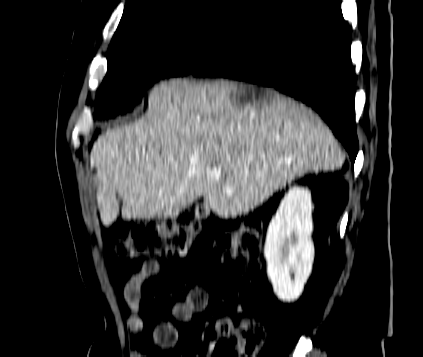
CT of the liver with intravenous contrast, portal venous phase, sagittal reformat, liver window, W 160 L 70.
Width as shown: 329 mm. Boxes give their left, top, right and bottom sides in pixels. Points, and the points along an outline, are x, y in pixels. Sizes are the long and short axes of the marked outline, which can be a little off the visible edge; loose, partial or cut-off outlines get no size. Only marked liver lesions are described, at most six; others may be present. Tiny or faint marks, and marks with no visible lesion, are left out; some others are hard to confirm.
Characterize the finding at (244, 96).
Hypoattenuating, poorly enhancing lesion in the right liver lobe, subcapsular. It measures about 45 HU against about 85 HU in the liver around it.
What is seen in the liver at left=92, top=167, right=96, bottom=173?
Hypoattenuating lesion in the right lobe, toward the front, about 0.6 x 0.4 cm. At this size it is too small to characterize.